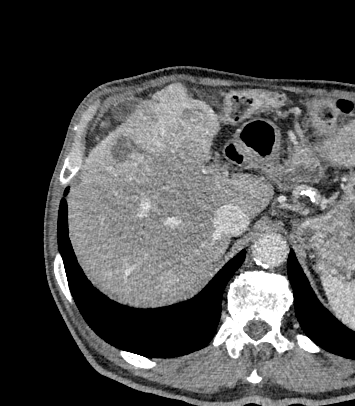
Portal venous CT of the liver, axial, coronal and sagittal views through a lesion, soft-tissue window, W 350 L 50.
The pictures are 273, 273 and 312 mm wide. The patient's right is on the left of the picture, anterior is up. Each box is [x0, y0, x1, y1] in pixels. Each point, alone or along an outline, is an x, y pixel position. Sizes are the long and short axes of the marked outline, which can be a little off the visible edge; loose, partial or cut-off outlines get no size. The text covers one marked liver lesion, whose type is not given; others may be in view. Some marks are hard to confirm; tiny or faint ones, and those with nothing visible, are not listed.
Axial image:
A hypoattenuating lesion is seen in the right lobe; it measures about 19 by 16 mm on this slice. It is hypoattenuating to the liver parenchyma by about 60 HU (35 versus 95 HU). It is well defined. Its bounding box is [111, 137, 130, 161].
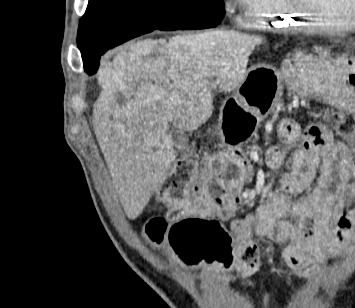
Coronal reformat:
Location on the image: (120, 98).
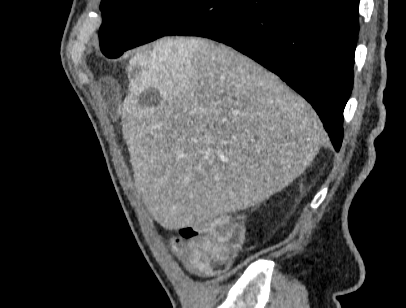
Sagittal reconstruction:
19 by 16 mm. Position: [137, 87, 161, 107].
Impression: Hypoattenuating lesion in the right lobe.